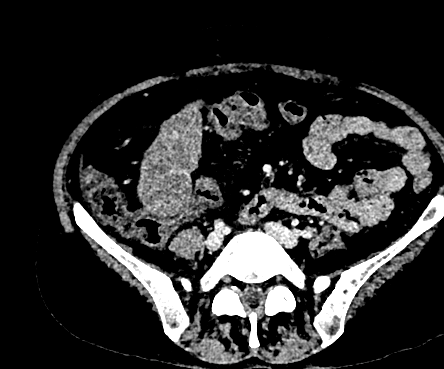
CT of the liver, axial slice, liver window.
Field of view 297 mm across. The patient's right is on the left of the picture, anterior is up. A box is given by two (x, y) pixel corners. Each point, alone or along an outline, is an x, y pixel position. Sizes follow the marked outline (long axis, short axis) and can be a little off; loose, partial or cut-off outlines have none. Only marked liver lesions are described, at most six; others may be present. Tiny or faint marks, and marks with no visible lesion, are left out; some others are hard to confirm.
{"findings": "Hypoattenuating lesion in the liver.", "appearance": "Its attenuation is about 30 HU; the adjacent liver is about 50 HU.", "position": "(181, 149).", "impression": "Hypoattenuating lesion in the liver."}